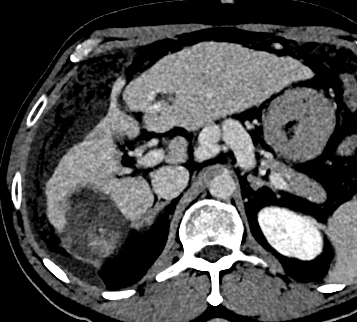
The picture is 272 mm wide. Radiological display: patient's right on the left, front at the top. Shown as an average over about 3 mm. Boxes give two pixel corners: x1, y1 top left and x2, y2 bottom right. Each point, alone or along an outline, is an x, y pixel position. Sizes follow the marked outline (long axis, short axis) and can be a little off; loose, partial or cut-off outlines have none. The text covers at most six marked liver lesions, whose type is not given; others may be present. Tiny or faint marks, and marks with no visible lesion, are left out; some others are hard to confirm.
Liver CT, portal venous phase, axial slice, narrow liver window (level 90, width 200 HU).
This slice shows a hypoattenuating mass lesion in the right liver lobe, posteriorly. It measures about 45 HU against about 100 HU in the liver around it. It enhances only in part, measuring from about 25 to 85 HU. Position: (98, 228).